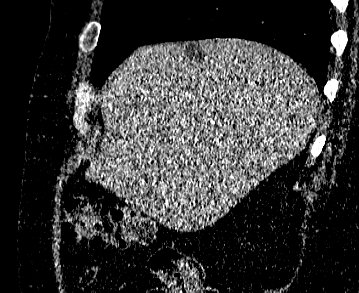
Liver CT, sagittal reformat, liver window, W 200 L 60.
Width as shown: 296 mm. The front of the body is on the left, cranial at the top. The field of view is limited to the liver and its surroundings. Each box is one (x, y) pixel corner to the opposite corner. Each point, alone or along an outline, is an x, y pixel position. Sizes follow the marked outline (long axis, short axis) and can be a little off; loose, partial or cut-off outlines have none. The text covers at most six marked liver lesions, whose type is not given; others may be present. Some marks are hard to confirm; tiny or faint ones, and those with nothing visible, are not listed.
On this image: There is a hypoattenuating lesion in the right liver lobe, measuring about 18 x 14 mm. It is hypoattenuating to the liver parenchyma by about 55 HU (10 versus 65 HU). Its outline runs through 191,43 198,45 204,53 203,59 199,62 194,62 189,60 185,54 186,45.
IMPRESSION: Hypoattenuating lesion in the right liver lobe, 1.8 cm on this plane.